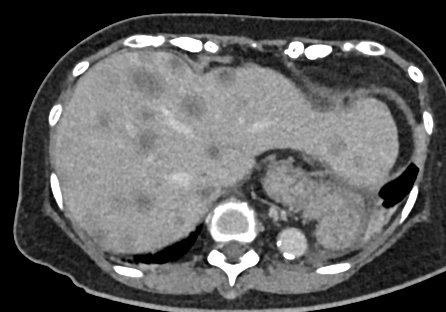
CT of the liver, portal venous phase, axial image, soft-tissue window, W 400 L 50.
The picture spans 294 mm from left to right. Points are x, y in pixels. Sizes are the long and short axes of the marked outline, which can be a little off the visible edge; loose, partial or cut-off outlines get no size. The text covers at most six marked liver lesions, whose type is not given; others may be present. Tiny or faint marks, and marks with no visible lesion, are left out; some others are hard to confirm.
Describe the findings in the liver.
There are at least 16 marked areas on this slice; they are parts of at least 12 liver lesions. (1a) Hypoattenuating part, in the right lobe, at (139, 200). (2a) Ovoid hypoattenuating, poorly enhancing part, 26 by 17 mm, in the liver, at (151, 84). (1b) Hypoattenuating part in the right hepatic lobe, toward the back, at (91, 223). (2b) Rounded hypoattenuating, poorly enhancing part, 18 by 17 mm, in the liver, at (192, 107). (3) 16 by 14 mm round poorly enhancing, hypoattenuating lesion in the right liver lobe, at (146, 141). (4) Round poorly enhancing, hypoattenuating lesion, in the left liver lobe, subcapsular, at (226, 77). It is larger on the slices below.
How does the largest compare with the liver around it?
Part 1a is hypoattenuating to the liver parenchyma by about 25 HU (70 versus 95 HU). It is partially enhancing, ranging from about 35 to 85 HU.